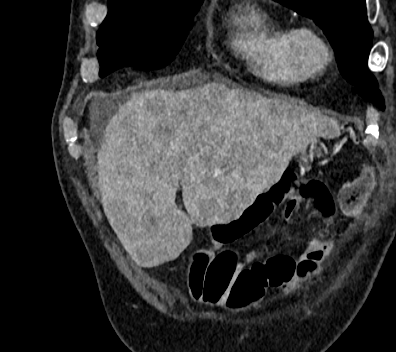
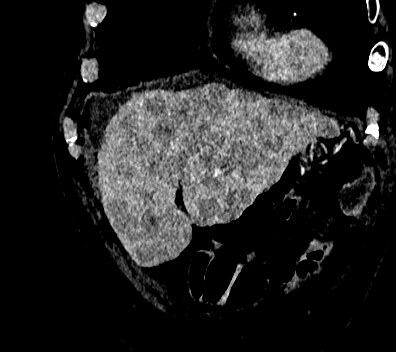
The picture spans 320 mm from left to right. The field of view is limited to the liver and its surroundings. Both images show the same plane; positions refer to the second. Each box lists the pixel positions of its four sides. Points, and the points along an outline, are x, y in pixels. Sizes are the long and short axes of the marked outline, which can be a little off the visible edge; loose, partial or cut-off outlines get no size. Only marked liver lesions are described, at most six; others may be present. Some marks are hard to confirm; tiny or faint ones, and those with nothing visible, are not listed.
Portal venous CT of the liver, coronal reformatted image, soft-tissue window, then liver window.
Findings: This plane shows at least three marked areas that join into one lesion outside it. (1a) Large hypoattenuating part mostly in the left hepatic lobe, at (229, 169). (1b) Large lobulated slightly hypoattenuating part in the liver, abutting the liver capsule, at (145, 234). (1c) 1.7 x 1.1 cm ovoid poorly enhancing, hypoattenuating part in the left hepatic lobe, within left=237, top=90, right=257, bottom=103. Part 1a is hypoattenuating to the liver parenchyma by about 20 HU (70 versus 90 HU). It may consist of adjoining lesions.